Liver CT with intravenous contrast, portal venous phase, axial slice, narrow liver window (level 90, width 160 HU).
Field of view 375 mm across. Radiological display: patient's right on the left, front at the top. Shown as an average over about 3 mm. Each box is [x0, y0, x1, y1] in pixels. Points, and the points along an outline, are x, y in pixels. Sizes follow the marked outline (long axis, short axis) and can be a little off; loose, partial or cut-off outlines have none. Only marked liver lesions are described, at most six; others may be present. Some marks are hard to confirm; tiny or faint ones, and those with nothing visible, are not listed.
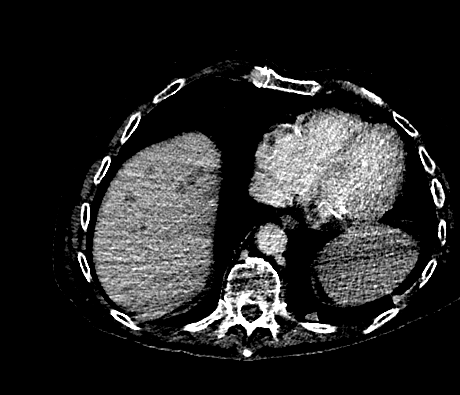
This slice shows three marked liver lesions. (1) Hypoattenuating lesion, in the liver, at (193, 178). (2) Hypoattenuating lesion, 9 mm, in the right liver lobe, within [146, 165, 155, 175]. (3) Hypoattenuating focal lesion, 10 x 7 mm, in the right lobe, within [125, 193, 136, 202]. Lesion 1 is hypoattenuating to the liver parenchyma by about 30 HU (65 versus 95 HU). Its outline is notched, as when neighboring lesions touch.